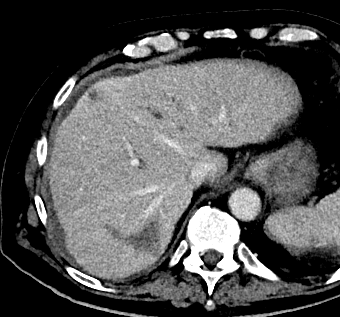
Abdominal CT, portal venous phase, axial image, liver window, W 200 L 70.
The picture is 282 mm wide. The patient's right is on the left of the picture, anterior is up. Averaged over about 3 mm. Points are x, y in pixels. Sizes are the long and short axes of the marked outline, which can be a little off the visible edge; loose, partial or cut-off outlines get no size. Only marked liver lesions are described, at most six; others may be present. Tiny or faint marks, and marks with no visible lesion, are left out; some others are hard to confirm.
Findings: This slice shows two marked liver lesions. (1) Round poorly enhancing, hypoattenuating mass lesion, 3.2 x 2.8 cm, in the right hepatic lobe, posteriorly, at (148, 239). (2) Round hypoattenuating, poorly enhancing lesion in the right lobe, toward the front, at (94, 95). This slice passes near its upper end. Lesion 1 is hypoattenuating to the liver parenchyma by about 45 HU (50 versus 95 HU).
Conclusion: Multiple liver lesions in the right lobe, up to 3.2 cm here.